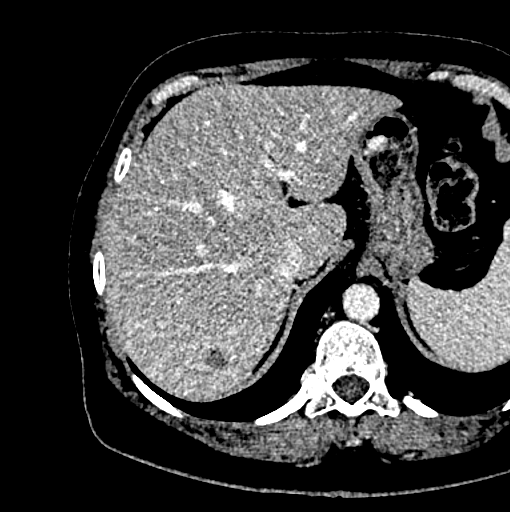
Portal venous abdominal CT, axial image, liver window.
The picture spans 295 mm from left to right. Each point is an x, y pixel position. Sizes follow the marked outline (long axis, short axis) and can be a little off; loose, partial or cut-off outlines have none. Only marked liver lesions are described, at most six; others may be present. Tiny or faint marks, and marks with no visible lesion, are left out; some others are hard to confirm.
This slice shows a poorly enhancing, hypoattenuating focal lesion in the right lobe, about 13 x 11 mm. It is hypoattenuating to the liver parenchyma by about 40 HU (45 versus 85 HU). Location on the image: (215, 358).